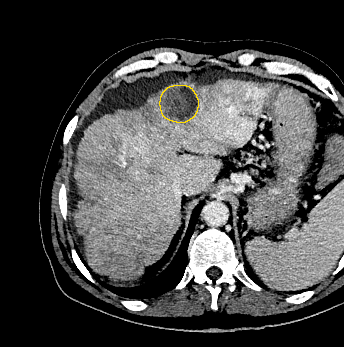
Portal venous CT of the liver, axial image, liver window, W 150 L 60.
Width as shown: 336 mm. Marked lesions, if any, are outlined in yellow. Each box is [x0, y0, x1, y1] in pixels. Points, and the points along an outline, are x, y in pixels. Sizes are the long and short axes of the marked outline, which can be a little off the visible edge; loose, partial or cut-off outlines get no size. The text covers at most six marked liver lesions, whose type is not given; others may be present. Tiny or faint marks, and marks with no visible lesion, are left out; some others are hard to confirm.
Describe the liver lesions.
Rounded hypoattenuating, poorly enhancing mass lesion in the left lobe, about 37 x 37 mm.
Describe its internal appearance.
Its attenuation is about 35 HU; the adjacent liver is about 75 HU.